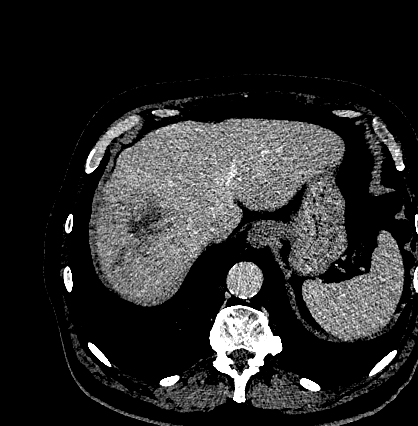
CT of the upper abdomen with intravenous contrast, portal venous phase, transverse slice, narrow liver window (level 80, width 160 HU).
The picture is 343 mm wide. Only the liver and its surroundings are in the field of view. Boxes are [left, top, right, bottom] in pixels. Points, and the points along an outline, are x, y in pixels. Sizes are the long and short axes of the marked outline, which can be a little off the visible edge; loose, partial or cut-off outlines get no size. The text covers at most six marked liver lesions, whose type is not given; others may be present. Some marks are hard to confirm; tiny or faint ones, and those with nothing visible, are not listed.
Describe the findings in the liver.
A large mass lesion with heterogeneous contrast enhancement is seen mainly in the right lobe.
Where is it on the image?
Position: (139, 248).